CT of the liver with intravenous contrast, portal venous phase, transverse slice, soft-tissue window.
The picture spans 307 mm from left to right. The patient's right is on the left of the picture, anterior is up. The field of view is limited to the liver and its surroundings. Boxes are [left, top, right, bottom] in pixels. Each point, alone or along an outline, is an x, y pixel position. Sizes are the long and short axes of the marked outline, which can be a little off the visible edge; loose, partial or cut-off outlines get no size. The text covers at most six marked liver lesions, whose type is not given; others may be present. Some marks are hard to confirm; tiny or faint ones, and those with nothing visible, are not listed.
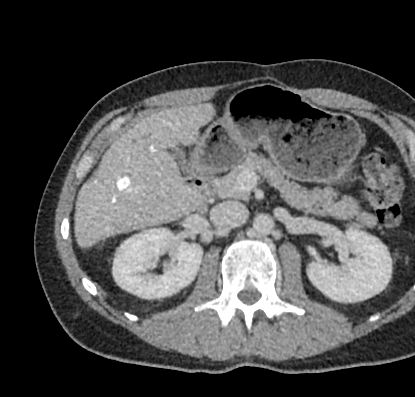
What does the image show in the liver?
Rounded hyperattenuating focal lesion in the right liver lobe, about 1.0 x 0.8 cm.
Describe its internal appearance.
It measures about 245 HU against about 105 HU in the liver around it.
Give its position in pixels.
Outline: 120,178 128,179 129,183 126,187 121,188 117,185 117,181.